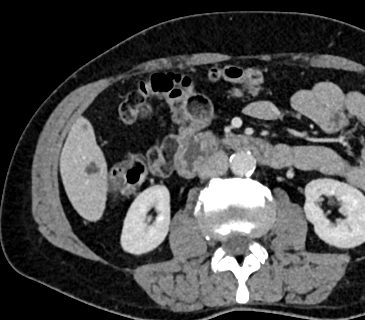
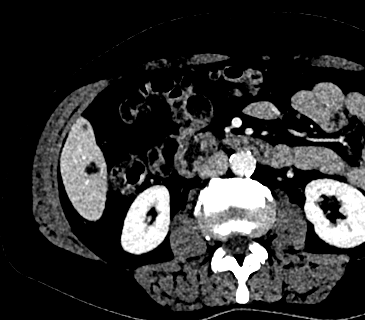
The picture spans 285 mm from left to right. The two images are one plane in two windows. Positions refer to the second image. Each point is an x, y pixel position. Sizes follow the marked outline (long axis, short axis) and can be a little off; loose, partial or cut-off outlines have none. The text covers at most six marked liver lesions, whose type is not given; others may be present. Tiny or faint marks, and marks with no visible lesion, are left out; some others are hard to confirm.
Portal venous abdominal CT, transverse slice, shown in an abdominal window and a narrow liver window.
Findings: Two marked liver lesions are seen on this slice. (1) Rounded hypoattenuating focal lesion, 11 x 10 mm, in the right lobe, at (92, 168). (2) Hypoattenuating lesion, in the right lobe, at (84, 127). It is larger on the slices below. Lesion 1's attenuation is about 10 HU; the adjacent liver is about 105 HU. Its margin is well defined.
Conclusion: Two liver lesions in the right lobe, the largest 1.1 cm on this slice.